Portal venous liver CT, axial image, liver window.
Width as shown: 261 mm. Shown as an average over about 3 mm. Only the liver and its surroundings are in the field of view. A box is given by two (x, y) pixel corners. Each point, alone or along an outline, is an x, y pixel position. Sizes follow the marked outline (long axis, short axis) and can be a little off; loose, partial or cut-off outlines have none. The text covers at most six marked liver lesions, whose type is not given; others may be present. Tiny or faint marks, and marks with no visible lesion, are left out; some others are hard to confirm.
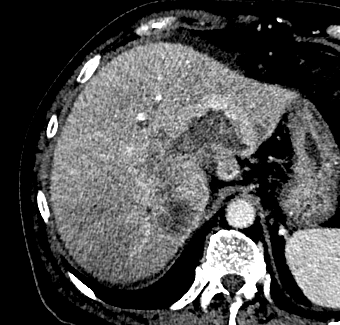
{"findings": "This slice shows two marked liver lesions. (1) Large hypoattenuating mass, in the liver, at (209, 143). (2) 12 x 10 mm hypoattenuating lesion in the left lobe, outline (256, 123) (262, 123) (266, 126) (266, 133) (262, 137) (259, 137) (256, 134) (254, 129) (254, 125).", "appearance": "Lesion 1 is hypoattenuating to the liver parenchyma by about 40 HU (60 versus 100 HU). It is partially enhancing, ranging from about 30 to 95 HU. It may consist of adjoining lesions.", "impression": "Multiple liver lesions in both lobes."}